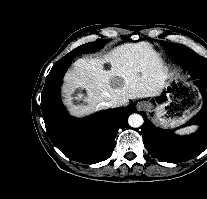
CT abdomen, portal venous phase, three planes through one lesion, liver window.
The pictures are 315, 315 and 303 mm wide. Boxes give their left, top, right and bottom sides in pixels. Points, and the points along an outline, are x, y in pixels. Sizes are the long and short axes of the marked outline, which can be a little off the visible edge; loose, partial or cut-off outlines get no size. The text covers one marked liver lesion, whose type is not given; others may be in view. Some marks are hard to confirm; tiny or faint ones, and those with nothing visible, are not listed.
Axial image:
Rounded hypoattenuating mass mainly in the right lobe, about 30 by 29 mm. It is hypoattenuating to the liver parenchyma by about 40 HU (70 versus 110 HU). It lies within left=71, top=88, right=87, bottom=105.
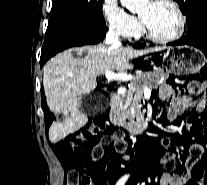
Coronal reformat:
26 by 20 mm. Its bounding box is left=71, top=46, right=87, bottom=58.
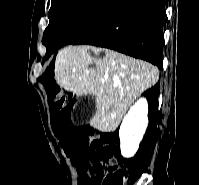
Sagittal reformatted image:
It lies at (96, 52).
Impression: Rounded hypoattenuating mass mainly in the right lobe.